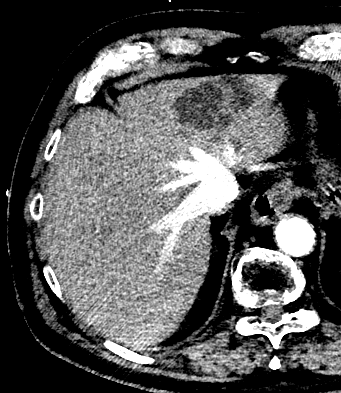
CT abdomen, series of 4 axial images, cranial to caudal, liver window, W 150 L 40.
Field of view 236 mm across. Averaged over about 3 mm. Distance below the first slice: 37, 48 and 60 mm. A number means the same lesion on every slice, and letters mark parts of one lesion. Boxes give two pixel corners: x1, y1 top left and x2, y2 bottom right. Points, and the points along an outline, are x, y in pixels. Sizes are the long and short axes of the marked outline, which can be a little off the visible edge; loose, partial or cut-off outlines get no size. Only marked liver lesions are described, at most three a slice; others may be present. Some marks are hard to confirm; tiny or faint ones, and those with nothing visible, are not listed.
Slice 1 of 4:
This slice shows two marked liver lesions. (1) Lobulated hypoattenuating focal lesion in the liver, subcapsular, 5.6 x 3.4 cm overall, within x1=174 y1=73 x2=251 y2=128. (2) Hypoattenuating lesion in the liver, at (236, 144). This slice passes near its lower end. Lesion 1 is hypoattenuating to the liver parenchyma by about 40 HU (10 versus 50 HU). Its outline is notched, as when neighboring lesions touch.
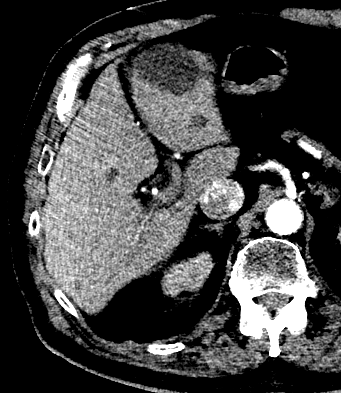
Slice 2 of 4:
There are three marked areas on this slice; they are parts of two liver lesions. (1a) 5.4 x 3.5 cm hypoattenuating part in the liver, within x1=133 y1=44 x2=210 y2=94. (1b) 1.1 x 0.9 cm rounded hypoattenuating part in the liver, within x1=192 y1=115 x2=206 y2=127. (3) Hypoattenuating lesion, 0.9 x 0.7 cm, in the right liver lobe, within x1=106 y1=168 x2=117 y2=180. Part 1a measures about 0 HU against about 45 HU in the liver around it.
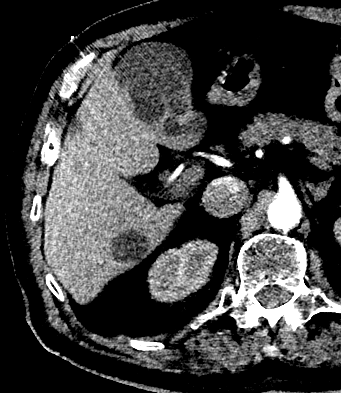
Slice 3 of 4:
Three focal liver lesions are marked on this slice. (1) Hypoattenuating focal lesion, 7.8 x 5.8 cm overall, in the liver, within x1=112 y1=41 x2=205 y2=135. (4) Round hypoattenuating lesion in the right liver lobe, abutting the liver capsule, at (128, 246). It is larger on the slices below. (5) 1.1 x 0.9 cm rounded hypoattenuating lesion in the right lobe, toward the front, abutting the liver capsule, within x1=69 y1=119 x2=81 y2=133. Lesion 1 is hypoattenuating to the liver parenchyma by about 35 HU (10 versus 45 HU). Its outline is notched, as when neighboring lesions touch.
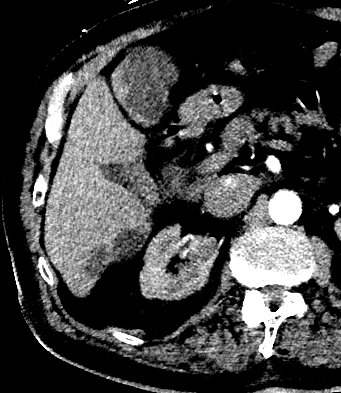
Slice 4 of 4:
This slice shows three marked areas, which belong to two liver lesions. (1) 5.1 x 3.8 cm hypoattenuating focal lesion in the liver, within x1=122 y1=46 x2=177 y2=118. (4a) Hypoattenuating part in the right lobe, at (128, 243). It is larger on the slices below. (4b) Oval hypoattenuating part in the right lobe, abutting the liver capsule, at (94, 267). It is larger on the slices below. Lesion 1's attenuation is about 20 HU; the adjacent liver is about 60 HU.
IMPRESSION: Five marked liver lesions are seen on these slices in both lobes. The largest has a longest axial diameter of 78 mm over all slices, spans 87 mm from top to bottom and holds about 110 mL.